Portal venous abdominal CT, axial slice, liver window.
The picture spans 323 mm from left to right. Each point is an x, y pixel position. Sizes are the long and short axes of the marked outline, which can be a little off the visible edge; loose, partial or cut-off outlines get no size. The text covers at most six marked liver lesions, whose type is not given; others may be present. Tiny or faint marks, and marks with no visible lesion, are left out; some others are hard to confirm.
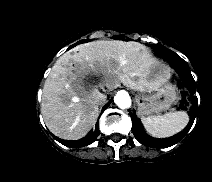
- Findings: At least four marked liver lesions are seen on this slice. (1) Lobulated hypoattenuating mass, 102 by 62 mm overall, in the liver, at (83, 77). (2) 36 by 22 mm oval hypoattenuating mass lesion in the left hepatic lobe, at (156, 69). (3) Round hypoattenuating focal lesion, 10 by 9 mm, in the left hepatic lobe, at (135, 78). (4) Hypoattenuating lesion, 3 mm, in the liver, at (71, 53). At this size, lesion 4 is too small to characterize.
- Appearance: Lesion 1's attenuation is about 90 HU; the adjacent liver is about 115 HU. Its outline is notched, as when neighboring lesions touch.
- Impression: Multiple liver lesions in both lobes, up to 10.2 cm here. All are hypoattenuating to the liver.